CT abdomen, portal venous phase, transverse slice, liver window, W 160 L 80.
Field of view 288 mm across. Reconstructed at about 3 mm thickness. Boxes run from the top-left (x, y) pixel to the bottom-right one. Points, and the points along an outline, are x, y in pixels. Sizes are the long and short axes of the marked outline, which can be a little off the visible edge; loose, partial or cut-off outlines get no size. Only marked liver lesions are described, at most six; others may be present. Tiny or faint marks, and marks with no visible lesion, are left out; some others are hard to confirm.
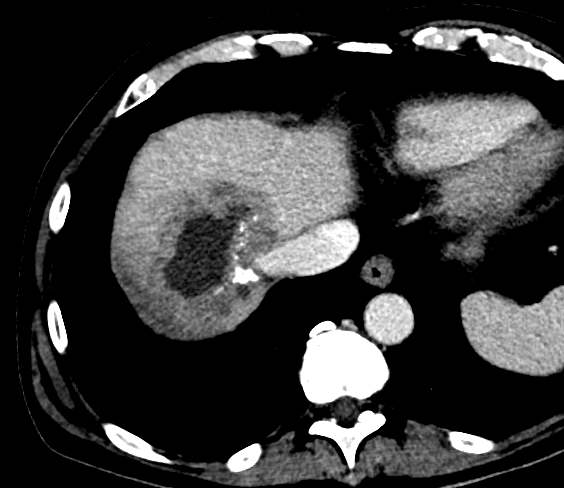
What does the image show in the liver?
A large hypoattenuating mass is seen mainly in the right lobe, subcapsular.
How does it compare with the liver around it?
It measures about 60 HU against about 100 HU in the liver around it. It is partially enhancing, ranging from about 15 to 90 HU.
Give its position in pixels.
Position: (215, 235).